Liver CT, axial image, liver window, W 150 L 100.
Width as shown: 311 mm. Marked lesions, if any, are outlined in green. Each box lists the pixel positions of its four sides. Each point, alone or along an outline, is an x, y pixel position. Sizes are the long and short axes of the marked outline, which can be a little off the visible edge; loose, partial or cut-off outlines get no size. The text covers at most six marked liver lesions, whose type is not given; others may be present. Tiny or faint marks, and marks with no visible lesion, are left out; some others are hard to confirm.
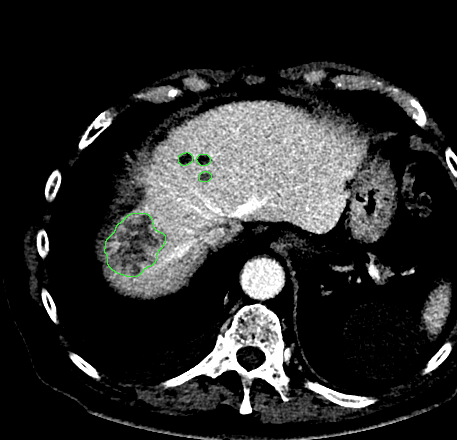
{"findings": "This slice shows four marked liver lesions. (1) Hypoattenuating mass lesion, 44 by 35 mm, in the right lobe, at (134, 245). (2) Hypoattenuating lesion, 9 by 7 mm, in the liver, at (184, 159). (3) Hypoattenuating focal lesion, 8 mm, in the left lobe, at (202, 159). (4) Hypoattenuating focal lesion, 8 by 6 mm, in the liver, at (205, 176). At this size, lesions 3 and 4 are too small to characterize.", "appearance": "Lesion 1's attenuation is about 75 HU; the adjacent liver is about 120 HU. Its attenuation is heterogeneous, from about 50 to 110 HU.", "impression": "Multiple liver lesions in both lobes, up to 4.4 cm here. All are hypoattenuating to the liver."}